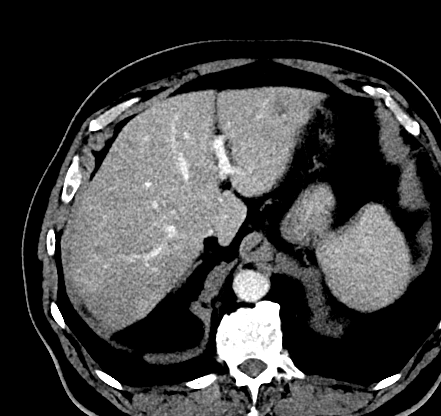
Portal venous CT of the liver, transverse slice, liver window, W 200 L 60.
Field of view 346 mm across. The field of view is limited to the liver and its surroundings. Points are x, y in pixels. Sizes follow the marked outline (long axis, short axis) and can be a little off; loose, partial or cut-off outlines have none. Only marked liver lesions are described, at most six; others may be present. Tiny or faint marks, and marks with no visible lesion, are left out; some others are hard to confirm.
Findings: At least two marked liver lesions are seen on this slice. (1) Ovoid hypoattenuating lesion, 14 x 10 mm, in the left liver lobe, at (279, 109). (2) Hypoattenuating focal lesion, in the right liver lobe, at (98, 248). Lesion 1 measures about 55 HU against about 80 HU in the liver around it.
Impression: Multiple liver lesions in both lobes, up to 1.4 cm here.